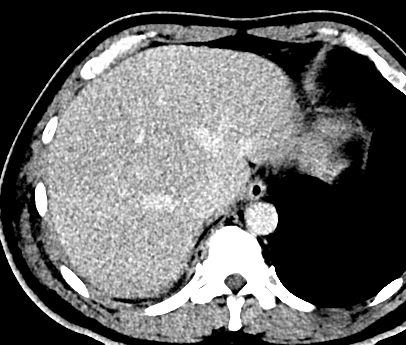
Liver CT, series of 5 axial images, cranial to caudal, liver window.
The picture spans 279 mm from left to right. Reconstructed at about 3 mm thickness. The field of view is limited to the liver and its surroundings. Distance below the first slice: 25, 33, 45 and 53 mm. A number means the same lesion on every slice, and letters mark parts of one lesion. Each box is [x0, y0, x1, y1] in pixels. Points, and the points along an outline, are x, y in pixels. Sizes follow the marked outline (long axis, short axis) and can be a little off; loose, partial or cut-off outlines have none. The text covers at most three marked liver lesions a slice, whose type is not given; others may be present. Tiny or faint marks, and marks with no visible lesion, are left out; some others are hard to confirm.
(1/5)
No liver lesion is outlined on this slice. Liver attenuation is about 80 HU.
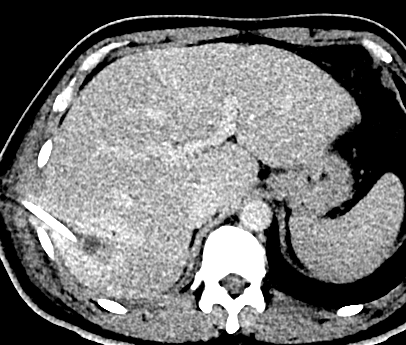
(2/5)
(1) A hypoattenuating lesion is seen in the right liver lobe, posteriorly. It is larger on the slices below. It measures about 35 HU against about 85 HU in the liver around it. Position: (95, 244).
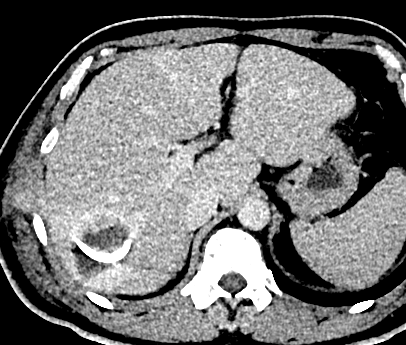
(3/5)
(1) A heterogeneous lesion is seen in the right hepatic lobe, toward the back. A markedly hyperattenuating focus of over 1000 HU lies within it at (102, 257). Position: (99, 245).
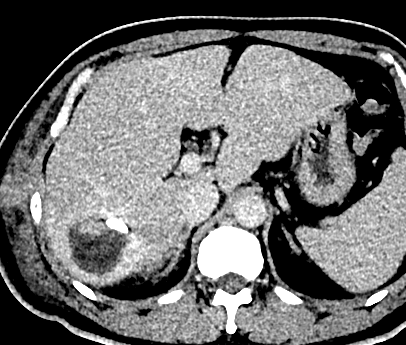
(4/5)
(1) This slice shows a rounded hypoattenuating lesion in the right lobe, posteriorly, about 41 by 38 mm. It is hypoattenuating to the liver parenchyma by about 65 HU (20 versus 85 HU). Its attenuation is heterogeneous, from about 0 to 75 HU. Position: [69, 221, 125, 274].
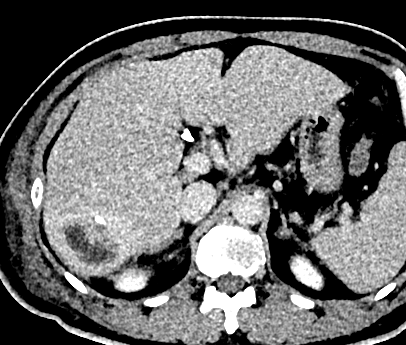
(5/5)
(1) An ovoid hypoattenuating lesion is seen in the right hepatic lobe, posteriorly; it measures about 40 by 25 mm on this slice. It measures about 30 HU against about 85 HU in the liver around it. It is heterogeneous, ranging from about 10 to 80 HU. Its bounding box is [64, 223, 115, 265].
IMPRESSION: One liver lesion is marked in the scan in the right lobe.